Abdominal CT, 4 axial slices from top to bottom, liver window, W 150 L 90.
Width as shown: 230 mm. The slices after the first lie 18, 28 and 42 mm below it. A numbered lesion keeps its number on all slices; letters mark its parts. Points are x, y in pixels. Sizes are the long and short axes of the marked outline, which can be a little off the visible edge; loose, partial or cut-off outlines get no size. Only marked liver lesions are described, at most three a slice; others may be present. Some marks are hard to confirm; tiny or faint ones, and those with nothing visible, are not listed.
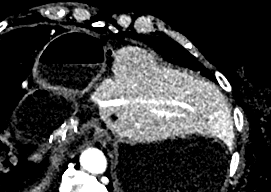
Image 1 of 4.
(1) This slice shows a hypoattenuating focal lesion in the liver, about 7 mm. It is too small to characterize. It lies at (113, 117).
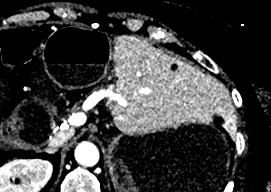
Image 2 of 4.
This slice shows two marked liver lesions. (2) 11 x 7 mm hypoattenuating lesion in the liver, at (216, 119). (3) Hypoattenuating lesion, 6 mm, in the liver, at (174, 66). Lesion 3 is too small to characterize. Lesion 2's margin is well defined.
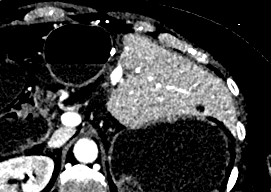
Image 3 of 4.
(4) This slice shows a hypoattenuating focal lesion in the liver, about 8 mm. Location on the image: (200, 108).
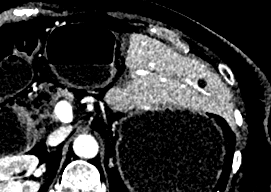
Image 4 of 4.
(5) Hypoattenuating lesion in the liver, about 8 mm. Position: (201, 83).
Impression: Five marked liver lesions are seen on these slices. The largest has a longest axial diameter of 11 mm over all slices, spans 10 mm from top to bottom and holds about 0.55 mL.